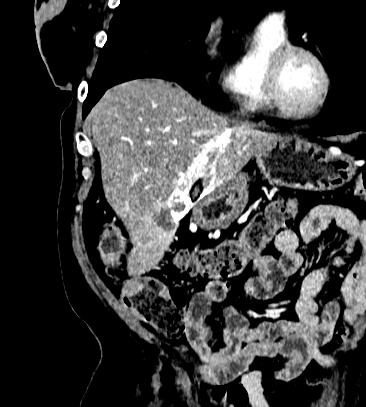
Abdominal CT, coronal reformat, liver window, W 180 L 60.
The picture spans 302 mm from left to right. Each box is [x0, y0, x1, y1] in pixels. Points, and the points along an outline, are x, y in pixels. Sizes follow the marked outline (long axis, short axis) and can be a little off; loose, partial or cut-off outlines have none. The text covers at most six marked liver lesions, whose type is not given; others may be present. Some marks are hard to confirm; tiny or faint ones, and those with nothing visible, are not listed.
There is a heterogeneous lesion in the liver. It could be a cluster of lesions or two adjacent lesions that have merged. A markedly hyperattenuating focus of over 300 HU lies within it at (184, 195). Position: (178, 203).